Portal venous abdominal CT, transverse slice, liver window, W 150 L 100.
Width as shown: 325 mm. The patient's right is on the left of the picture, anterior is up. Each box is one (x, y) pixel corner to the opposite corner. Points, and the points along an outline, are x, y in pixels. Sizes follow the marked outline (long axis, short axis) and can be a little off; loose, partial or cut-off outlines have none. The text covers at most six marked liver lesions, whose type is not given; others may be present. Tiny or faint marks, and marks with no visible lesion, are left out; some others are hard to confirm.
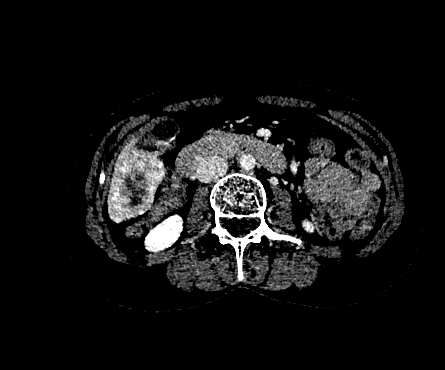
FINDINGS: There is a mildly hypoattenuating lesion in the right lobe. Its attenuation is about 100 HU; the adjacent liver is about 115 HU. It enhances unevenly, from about 45 to 145 HU. Location on the image: (145, 175).
Conclusion: Mildly hypoattenuating lesion in the right lobe on this slice.